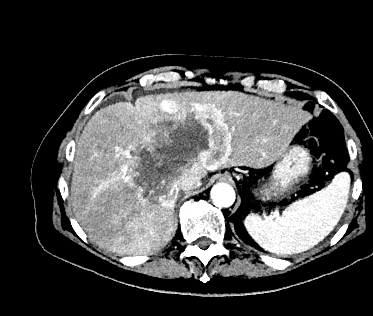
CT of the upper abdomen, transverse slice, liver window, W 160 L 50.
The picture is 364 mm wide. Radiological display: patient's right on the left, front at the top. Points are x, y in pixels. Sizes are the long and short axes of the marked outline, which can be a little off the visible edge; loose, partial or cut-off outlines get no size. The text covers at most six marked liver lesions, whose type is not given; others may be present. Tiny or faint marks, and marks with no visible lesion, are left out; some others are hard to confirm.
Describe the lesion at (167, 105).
Hyperattenuating lesion in the liver, about 14 x 9 mm. Its attenuation is about 135 HU; the adjacent liver is about 85 HU.
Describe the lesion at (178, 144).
Lobulated hypoattenuating lesion in the liver, about 109 x 76 mm overall. It measures about 50 HU against about 85 HU in the liver around it. Its attenuation is heterogeneous, from about 25 to 105 HU. It could be a cluster of lesions or two adjacent lesions that have merged.